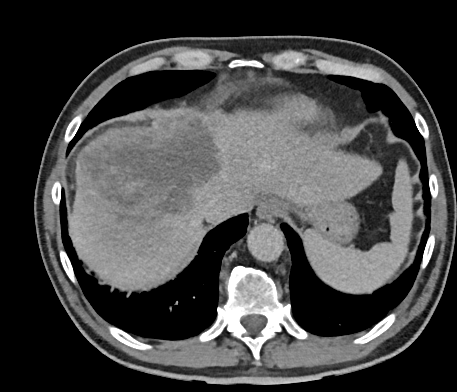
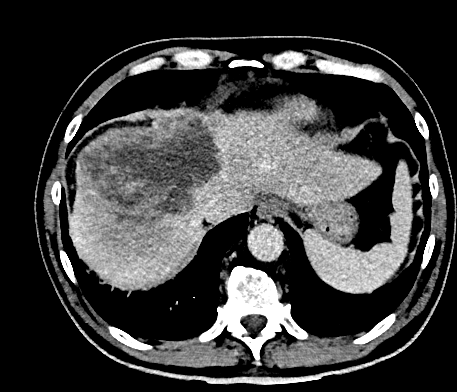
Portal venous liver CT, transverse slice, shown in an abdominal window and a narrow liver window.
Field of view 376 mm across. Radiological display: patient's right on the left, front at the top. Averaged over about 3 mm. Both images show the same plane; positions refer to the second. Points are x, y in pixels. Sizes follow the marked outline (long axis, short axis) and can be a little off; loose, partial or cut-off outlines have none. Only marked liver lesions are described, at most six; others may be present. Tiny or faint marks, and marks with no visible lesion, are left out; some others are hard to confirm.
FINDINGS: A poorly enhancing, hypoattenuating mass lesion is seen mostly in the right hepatic lobe; it measures about 120 by 80 mm on this slice. Its attenuation is about 40 HU; the adjacent liver is about 80 HU.
Conclusion: Poorly enhancing, hypoattenuating mass lesion mostly in the right hepatic lobe, 12.0 cm on this slice.